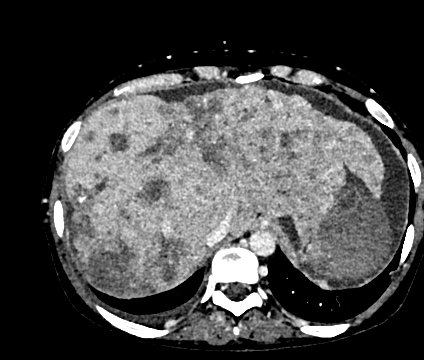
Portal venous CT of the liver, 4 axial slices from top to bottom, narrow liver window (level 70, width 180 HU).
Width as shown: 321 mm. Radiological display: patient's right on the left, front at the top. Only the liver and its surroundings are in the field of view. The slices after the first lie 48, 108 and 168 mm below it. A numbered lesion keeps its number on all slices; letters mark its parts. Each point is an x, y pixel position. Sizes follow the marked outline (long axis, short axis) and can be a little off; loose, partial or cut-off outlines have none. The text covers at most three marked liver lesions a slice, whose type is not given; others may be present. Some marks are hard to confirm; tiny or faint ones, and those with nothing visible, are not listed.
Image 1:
There are at least ten marked areas on this slice; they are parts of at least five liver lesions. (1a) Large slightly hypoattenuating part mostly in the left hepatic lobe, at (274, 156). (1b) Large hypoattenuating, poorly enhancing part, in the right lobe, subcapsular, at (119, 269). (1c) Hypoattenuating part mainly in the right lobe, at (155, 191). Part 1a's attenuation is about 80 HU; the adjacent liver is about 95 HU. It shows heterogeneous contrast enhancement, from about 50 to 105 HU.
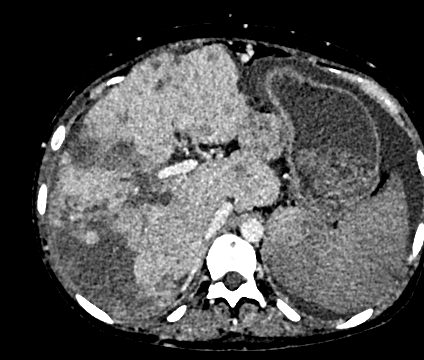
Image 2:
There are six marked areas on this slice; they are parts of two liver lesions. (1a) Large hypoattenuating part in the right lobe, at (101, 257). (1b) Hypoattenuating part in the right liver lobe, toward the back, at (166, 283). (1c) Hypoattenuating, poorly enhancing part, 16 x 8 mm, in the liver, at (161, 84). Part 1a is hypoattenuating to the liver parenchyma by about 45 HU (50 versus 95 HU). It is partially enhancing, ranging from about 30 to 85 HU.
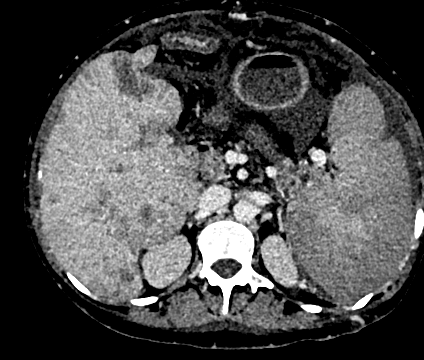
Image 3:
This slice shows seven marked areas, which belong to five liver lesions. (1a) Hypoattenuating part, in the liver, at (132, 78). This slice passes near its lower end. (2) Hypoattenuating focal lesion, in the liver, at (150, 132). (3) Round hypoattenuating lesion, 16 x 14 mm, in the right liver lobe, at (147, 216). Part 1a measures about 55 HU against about 100 HU in the liver around it. It enhances only in part, measuring from about 30 to 85 HU.
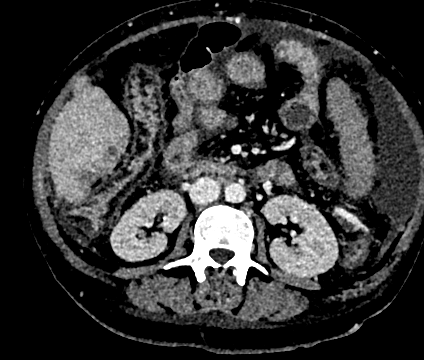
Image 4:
This slice shows two marked liver lesions. (4) Poorly enhancing, hypoattenuating focal lesion in the right lobe, at (86, 178). (5) 6 mm hypoattenuating focal lesion in the right lobe, at (112, 151). At this size, lesion 5 is too small to characterize. Lesion 4 measures about 60 HU against about 90 HU in the liver around it.
Summary: The scan holds more than 15 marked liver lesions in both lobes.